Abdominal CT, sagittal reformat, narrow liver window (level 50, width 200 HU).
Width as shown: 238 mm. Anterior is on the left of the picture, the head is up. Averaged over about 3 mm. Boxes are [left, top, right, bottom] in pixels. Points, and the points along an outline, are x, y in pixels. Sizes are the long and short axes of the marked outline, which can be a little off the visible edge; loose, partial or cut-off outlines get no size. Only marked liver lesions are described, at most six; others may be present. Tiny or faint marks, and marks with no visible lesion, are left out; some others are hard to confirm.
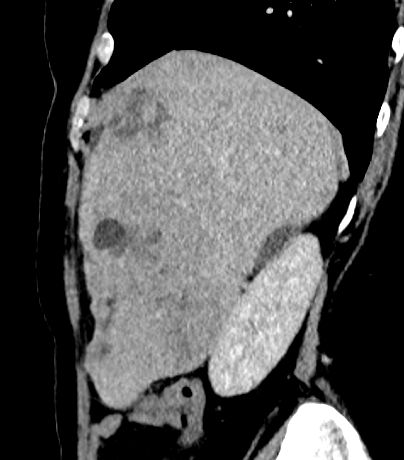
Findings: There are four marked areas on this plane; they are parts of three liver lesions. (1a) Large heterogeneous part in the right liver lobe, at (158, 243). (1b) Hypoattenuating part, 42 by 38 mm, in the liver, outline 134,85 142,85 143,87 159,90 163,95 163,101 169,118 165,124 165,137 160,143 114,143 103,133 102,122 111,108 111,105 120,93. (2) Hypoattenuating lesion, in the right hepatic lobe, anteriorly, at (100, 349). (3) Hypoattenuating lesion in the right hepatic lobe, posteriorly, at (281, 129). Part 1a's attenuation is heterogeneous, from about 15 to 80 HU. Its outline is notched, as when neighboring lesions touch.
Conclusion: Multiple liver lesions.